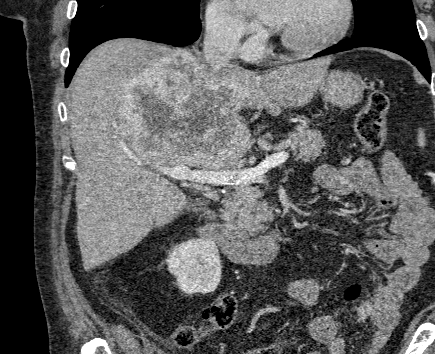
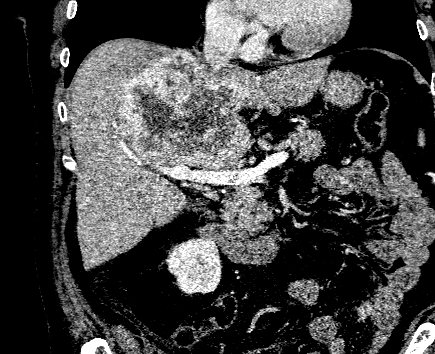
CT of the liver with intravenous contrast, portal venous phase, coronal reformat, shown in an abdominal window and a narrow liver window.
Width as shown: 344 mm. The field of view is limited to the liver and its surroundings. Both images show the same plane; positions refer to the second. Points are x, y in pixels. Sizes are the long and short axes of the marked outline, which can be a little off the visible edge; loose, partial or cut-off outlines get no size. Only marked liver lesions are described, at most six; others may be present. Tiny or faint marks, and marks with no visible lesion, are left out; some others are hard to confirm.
Findings: Large mass with heterogeneous enhancement in the liver. It enhances only in part, measuring from about 15 to 135 HU. Position: (174, 106).
Conclusion: Large mass with heterogeneous enhancement in the liver.